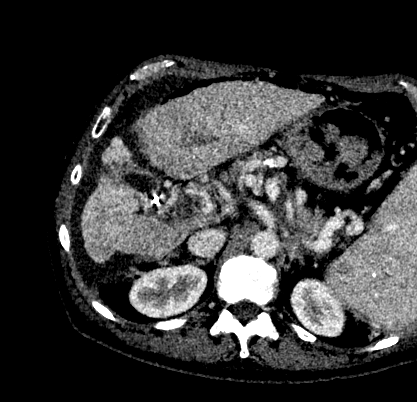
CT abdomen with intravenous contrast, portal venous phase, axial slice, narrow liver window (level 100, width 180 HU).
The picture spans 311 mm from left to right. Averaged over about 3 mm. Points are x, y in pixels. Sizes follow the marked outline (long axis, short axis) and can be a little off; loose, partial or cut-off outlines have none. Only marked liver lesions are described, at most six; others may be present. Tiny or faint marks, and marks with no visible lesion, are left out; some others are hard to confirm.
Hypoattenuating focal lesion in the liver. It measures about 80 HU against about 110 HU in the liver around it. Location on the image: (189, 140).